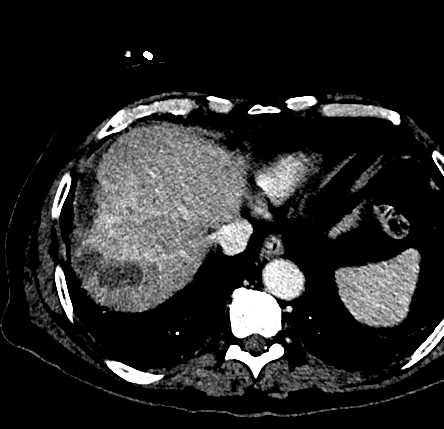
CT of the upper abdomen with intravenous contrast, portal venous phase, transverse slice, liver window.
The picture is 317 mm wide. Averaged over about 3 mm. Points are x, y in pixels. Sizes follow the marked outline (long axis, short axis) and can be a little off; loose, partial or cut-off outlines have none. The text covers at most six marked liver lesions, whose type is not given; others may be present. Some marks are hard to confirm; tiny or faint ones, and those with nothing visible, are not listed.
FINDINGS: Poorly enhancing, hypoattenuating mass lesion in the right liver lobe, about 5.1 x 2.1 cm. It measures about 40 HU against about 80 HU in the liver around it.
Conclusion: Poorly enhancing, hypoattenuating mass lesion in the right liver lobe, 5.1 cm on this slice.